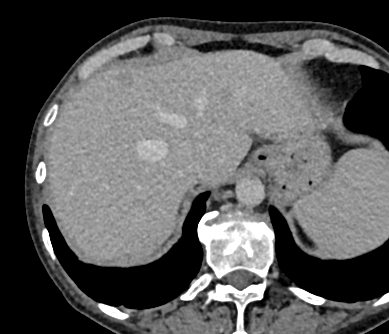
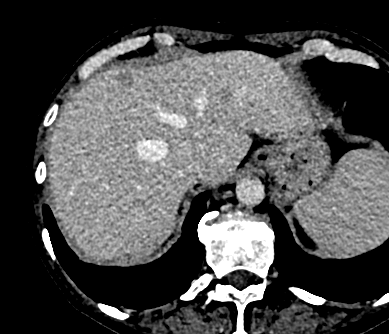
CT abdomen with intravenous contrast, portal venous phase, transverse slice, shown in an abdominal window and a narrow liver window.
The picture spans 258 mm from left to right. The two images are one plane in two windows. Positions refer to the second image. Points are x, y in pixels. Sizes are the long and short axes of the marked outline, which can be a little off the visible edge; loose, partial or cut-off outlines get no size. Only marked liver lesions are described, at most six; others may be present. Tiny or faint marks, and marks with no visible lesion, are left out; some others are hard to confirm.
{"findings": "There is a round hypoattenuating lesion in the liver, measuring about 11 by 9 mm.", "appearance": "It measures about 75 HU against about 95 HU in the liver around it.", "position": "It lies at (125, 79).", "impression": "Round hypoattenuating lesion in the liver, up to 1.1 cm here."}